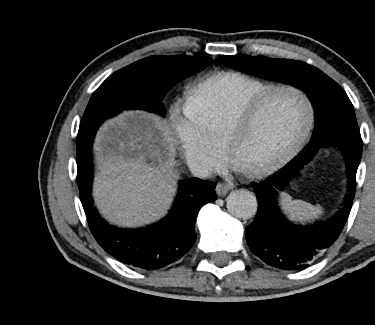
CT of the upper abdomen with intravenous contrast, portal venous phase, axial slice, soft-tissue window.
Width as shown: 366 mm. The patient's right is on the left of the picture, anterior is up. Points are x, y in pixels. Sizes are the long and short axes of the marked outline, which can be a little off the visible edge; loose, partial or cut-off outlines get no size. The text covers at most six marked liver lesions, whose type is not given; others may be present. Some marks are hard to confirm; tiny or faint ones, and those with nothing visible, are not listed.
- Findings: A large poorly enhancing, hypoattenuating mass lesion is seen mainly in the right lobe. It is larger on the slices below.
- Appearance: It is hypoattenuating to the liver parenchyma by about 40 HU (35 versus 75 HU).
- Position: (138, 135).
- Impression: Large poorly enhancing, hypoattenuating mass lesion mainly in the right lobe.